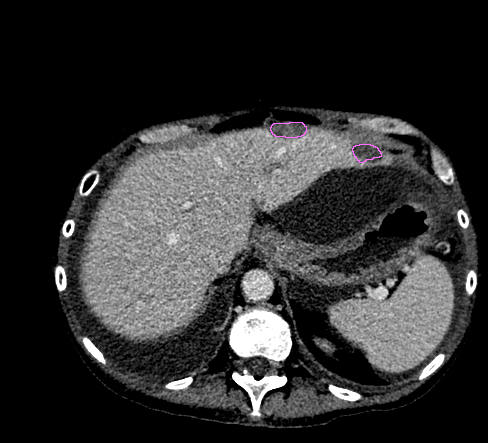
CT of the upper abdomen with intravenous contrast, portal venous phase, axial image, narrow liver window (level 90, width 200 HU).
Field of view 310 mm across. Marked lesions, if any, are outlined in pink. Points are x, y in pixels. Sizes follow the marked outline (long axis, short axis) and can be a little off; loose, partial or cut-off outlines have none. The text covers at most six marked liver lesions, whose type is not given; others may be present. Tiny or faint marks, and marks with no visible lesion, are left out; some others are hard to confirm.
- Findings: Two marked liver lesions are seen on this slice. (1) Hypoattenuating lesion, 22 by 9 mm, in the left liver lobe, abutting the liver capsule, at (293, 129). (2) 18 by 11 mm poorly enhancing, hypoattenuating lesion in the left liver lobe, at (362, 152).
- Appearance: Lesion 1 measures about 60 HU against about 110 HU in the liver around it.
- Impression: Multiple liver lesions in the left lobe, up to 2.2 cm here.